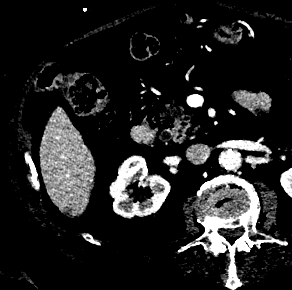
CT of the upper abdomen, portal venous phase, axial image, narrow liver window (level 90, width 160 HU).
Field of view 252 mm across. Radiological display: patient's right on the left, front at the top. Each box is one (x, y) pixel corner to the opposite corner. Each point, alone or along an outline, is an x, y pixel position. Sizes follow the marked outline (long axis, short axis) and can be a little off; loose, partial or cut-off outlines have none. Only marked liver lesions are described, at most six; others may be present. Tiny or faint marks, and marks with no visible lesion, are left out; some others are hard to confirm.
Hypoattenuating lesion in the right hepatic lobe, toward the back, abutting the liver capsule, about 0.8 cm. Location on the image: (64, 208) to (72, 215).